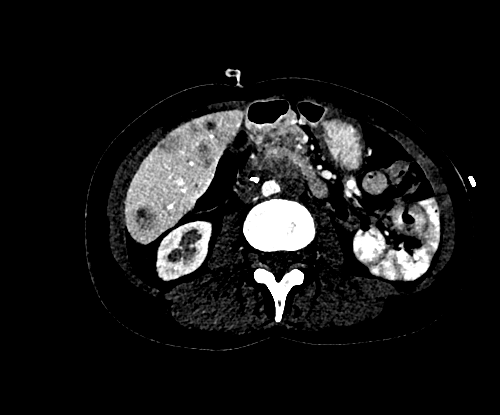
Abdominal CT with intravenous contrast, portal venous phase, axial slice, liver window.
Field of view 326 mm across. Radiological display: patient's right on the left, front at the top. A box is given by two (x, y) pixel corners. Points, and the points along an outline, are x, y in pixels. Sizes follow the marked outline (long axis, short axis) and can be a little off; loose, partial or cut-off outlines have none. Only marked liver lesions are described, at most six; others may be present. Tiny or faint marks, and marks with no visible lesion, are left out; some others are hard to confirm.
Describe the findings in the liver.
At least two marked liver lesions are seen on this slice. (1) 12 by 10 mm round hypoattenuating lesion in the right lobe, outline (141, 208) (148, 210) (152, 214) (152, 219) (147, 224) (141, 224) (136, 219) (136, 212). (2) Hypoattenuating lesion, 6 mm, in the liver, within (206, 121)-(214, 129). At this size, lesion 2 is too small to characterize.
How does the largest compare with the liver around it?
Lesion 1 measures about 85 HU against about 145 HU in the liver around it.